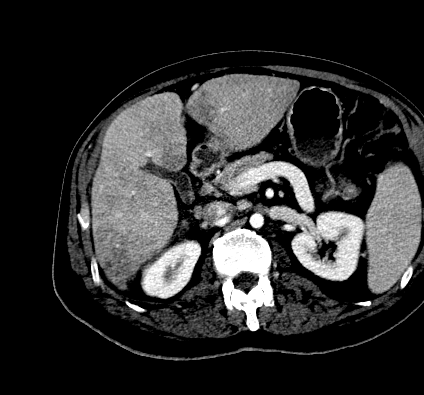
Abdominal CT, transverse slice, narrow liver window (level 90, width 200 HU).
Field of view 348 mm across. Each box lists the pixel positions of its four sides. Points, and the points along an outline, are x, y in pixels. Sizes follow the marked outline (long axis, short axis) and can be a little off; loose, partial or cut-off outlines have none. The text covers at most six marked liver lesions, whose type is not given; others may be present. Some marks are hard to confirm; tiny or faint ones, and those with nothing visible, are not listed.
This slice shows at least two marked liver lesions. (1) Hypoattenuating lesion in the right liver lobe, toward the back, subcapsular, at (116, 264). This slice passes near its lower end. (2) Hypoattenuating focal lesion mostly in the left hepatic lobe, at (205, 113). Lesion 1's attenuation is about 70 HU; the adjacent liver is about 90 HU.